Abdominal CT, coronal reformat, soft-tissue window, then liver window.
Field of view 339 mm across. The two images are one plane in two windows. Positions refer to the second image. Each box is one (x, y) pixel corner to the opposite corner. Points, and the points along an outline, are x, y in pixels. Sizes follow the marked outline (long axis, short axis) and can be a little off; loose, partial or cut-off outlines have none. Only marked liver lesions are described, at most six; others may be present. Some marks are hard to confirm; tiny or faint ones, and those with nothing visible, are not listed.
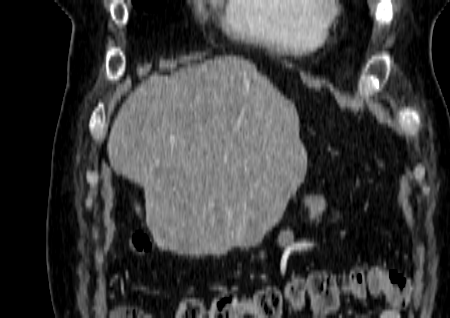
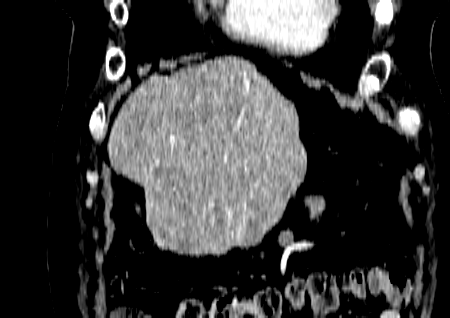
Two marked liver lesions are seen on this plane. (1) Mildly hypoattenuating lesion, in the left lobe, at (254, 226). (2) Mildly hypoattenuating lesion, in the liver, at (184, 245). Lesion 1 is hypoattenuating to the liver parenchyma by about 15 HU (55 versus 70 HU).